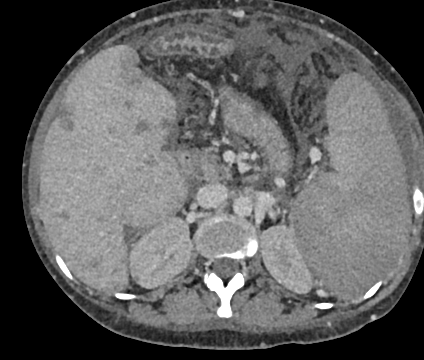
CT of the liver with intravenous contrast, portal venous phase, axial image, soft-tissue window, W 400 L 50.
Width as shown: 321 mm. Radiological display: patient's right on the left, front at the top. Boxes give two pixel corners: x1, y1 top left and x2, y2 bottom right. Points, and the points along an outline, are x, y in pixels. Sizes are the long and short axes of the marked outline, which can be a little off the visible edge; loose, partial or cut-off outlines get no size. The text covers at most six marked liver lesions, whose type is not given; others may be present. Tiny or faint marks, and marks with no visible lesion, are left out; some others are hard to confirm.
- Findings: This slice shows eight marked liver lesions. (1) Hypoattenuating lesion in the liver, at (131, 75). It is larger on the slices above. (2) Hypoattenuating, poorly enhancing lesion in the right liver lobe, anteriorly, at (64, 114). (3) Hypoattenuating lesion in the liver, at (142, 126). This slice passes near its lower end. (4) Hypoattenuating focal lesion, in the liver, at (166, 124). (5) 7 mm hypoattenuating focal lesion in the liver, outline 126,100 130,100 132,102 131,107 128,108 124,105 124,102. (6) Hypoattenuating lesion, 6 mm, in the right lobe, toward the back, outline 95,259 98,260 98,264 94,266 92,262. At this size, lesion 5 is too small to characterize.
- Appearance: Lesion 1 measures about 65 HU against about 95 HU in the liver around it.
- Impression: Eight liver lesions on this slice. All are hypoattenuating to the liver.